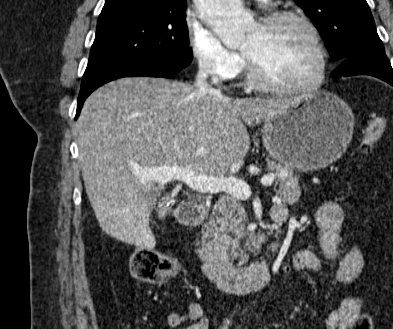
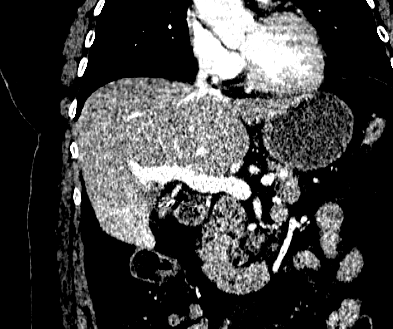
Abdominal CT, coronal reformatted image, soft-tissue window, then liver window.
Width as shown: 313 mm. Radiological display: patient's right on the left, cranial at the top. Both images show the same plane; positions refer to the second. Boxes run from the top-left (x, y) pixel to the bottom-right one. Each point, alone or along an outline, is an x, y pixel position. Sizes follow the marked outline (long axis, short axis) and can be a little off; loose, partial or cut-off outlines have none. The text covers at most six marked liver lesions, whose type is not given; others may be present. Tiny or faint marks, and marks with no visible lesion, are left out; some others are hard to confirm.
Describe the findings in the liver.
Hypoattenuating lesion in the right hepatic lobe.
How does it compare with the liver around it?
It measures about 45 HU against about 75 HU in the liver around it.
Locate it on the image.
Position: (149, 197).